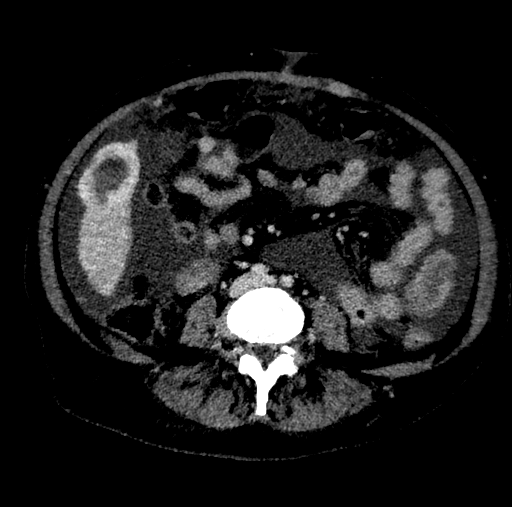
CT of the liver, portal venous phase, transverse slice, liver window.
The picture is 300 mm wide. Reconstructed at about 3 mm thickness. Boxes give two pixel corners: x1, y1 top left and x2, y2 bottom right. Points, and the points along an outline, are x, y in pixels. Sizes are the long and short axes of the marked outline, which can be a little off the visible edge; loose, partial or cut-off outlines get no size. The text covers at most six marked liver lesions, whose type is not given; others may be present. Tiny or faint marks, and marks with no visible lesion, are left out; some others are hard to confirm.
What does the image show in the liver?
There is a hypoattenuating focal lesion in the right lobe, measuring about 2.9 x 2.0 cm.
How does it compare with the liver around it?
Its attenuation is about 40 HU; the adjacent liver is about 110 HU. It is partially enhancing, ranging from about 10 to 80 HU.
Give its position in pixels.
Its edge follows 107,157 118,157 124,160 129,169 129,176 123,186 110,194 106,200 99,201 91,193 88,180 89,175 93,173 94,169.